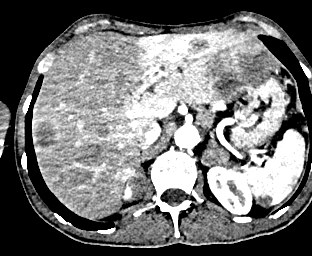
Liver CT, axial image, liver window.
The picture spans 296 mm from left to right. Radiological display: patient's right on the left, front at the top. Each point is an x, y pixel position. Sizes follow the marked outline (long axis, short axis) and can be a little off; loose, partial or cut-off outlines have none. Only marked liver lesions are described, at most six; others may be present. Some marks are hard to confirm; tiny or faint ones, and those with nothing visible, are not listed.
This slice shows three marked liver lesions. (1) 6.8 x 4.7 cm hypoattenuating lesion in the left hepatic lobe, at (228, 76). (2) Hypoattenuating lesion, 2.5 x 1.9 cm, in the right hepatic lobe, at (45, 134). (3) Lesion, 1.8 x 1.3 cm, in the left hepatic lobe, at (196, 45). Lesion 1 measures about 65 HU against about 105 HU in the liver around it.